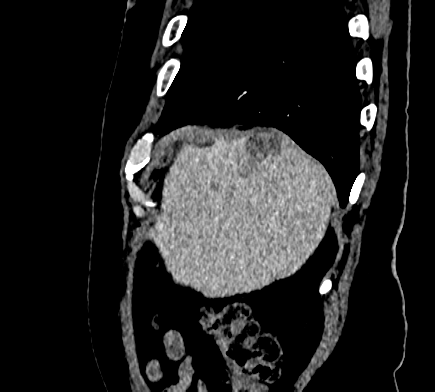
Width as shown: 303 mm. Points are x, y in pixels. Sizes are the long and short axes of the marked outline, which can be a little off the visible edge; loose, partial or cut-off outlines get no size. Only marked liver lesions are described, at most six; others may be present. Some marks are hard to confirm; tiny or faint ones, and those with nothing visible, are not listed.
CT of the liver, portal venous phase, sagittal reformat, liver window.
Findings: There is a lobulated hypoattenuating, poorly enhancing mass in the right hepatic lobe, measuring about 4.0 x 2.2 cm overall. It is hypoattenuating to the liver parenchyma by about 40 HU (50 versus 90 HU). It may consist of adjoining lesions.
Impression: Lobulated hypoattenuating, poorly enhancing mass in the right hepatic lobe, 4.0 cm on this plane.